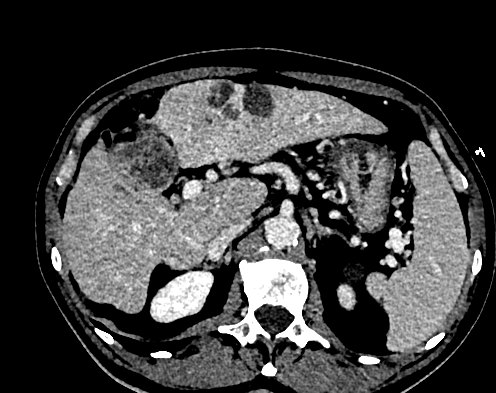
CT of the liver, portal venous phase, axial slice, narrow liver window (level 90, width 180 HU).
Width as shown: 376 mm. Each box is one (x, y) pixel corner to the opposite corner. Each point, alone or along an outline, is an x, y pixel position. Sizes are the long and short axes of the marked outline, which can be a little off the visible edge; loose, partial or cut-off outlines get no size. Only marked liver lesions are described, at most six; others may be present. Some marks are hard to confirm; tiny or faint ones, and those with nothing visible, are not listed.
Description: This slice shows three marked areas that join into one lesion outside it. (1a) Hypoattenuating part, mostly in the right hepatic lobe, at (149, 162). (1b) Hypoattenuating part, 2.8 x 2.4 cm, in the left liver lobe, outline 251,84 259,84 265,86 270,93 273,108 271,113 266,117 253,115 245,110 243,107 243,96 245,89. (1c) Hypoattenuating part, 3.1 x 2.2 cm, in the left liver lobe, outline 219,82 228,82 234,89 234,93 231,99 238,109 238,115 234,119 226,118 220,108 214,107 208,102 208,98 211,93 211,87. Part 1a's attenuation is about 55 HU; the adjacent liver is about 105 HU. It enhances only in part, measuring from about 30 to 95 HU.